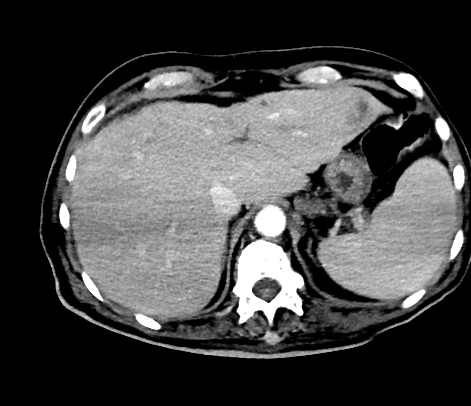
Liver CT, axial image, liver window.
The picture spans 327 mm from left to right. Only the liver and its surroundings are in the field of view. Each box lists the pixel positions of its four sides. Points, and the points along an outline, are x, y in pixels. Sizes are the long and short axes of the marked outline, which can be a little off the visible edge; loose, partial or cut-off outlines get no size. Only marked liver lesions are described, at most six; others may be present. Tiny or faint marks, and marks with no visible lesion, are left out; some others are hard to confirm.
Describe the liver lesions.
Oval hypoattenuating focal lesion in the left hepatic lobe, about 19 by 11 mm.
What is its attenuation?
It is hypoattenuating to the liver parenchyma by about 25 HU (60 versus 85 HU).
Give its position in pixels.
It lies within left=348, top=101, right=368, bottom=126.